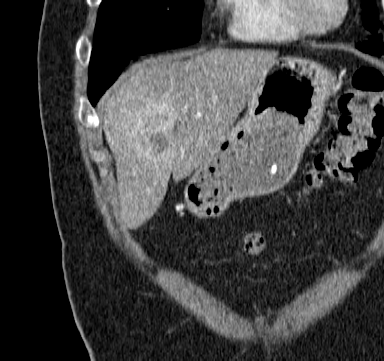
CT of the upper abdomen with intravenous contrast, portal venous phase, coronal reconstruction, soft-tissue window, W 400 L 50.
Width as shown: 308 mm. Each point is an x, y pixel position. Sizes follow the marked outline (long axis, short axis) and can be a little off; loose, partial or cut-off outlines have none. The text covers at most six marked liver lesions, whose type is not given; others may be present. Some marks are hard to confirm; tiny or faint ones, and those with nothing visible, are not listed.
There is a lobulated mass with heterogeneous enhancement in the liver. It ranges from about 45 to 145 HU. It may consist of adjoining lesions. It lies at (154, 141).